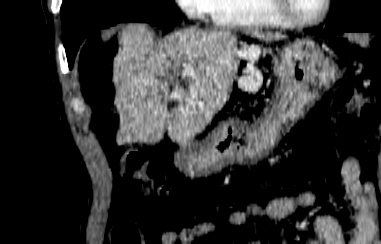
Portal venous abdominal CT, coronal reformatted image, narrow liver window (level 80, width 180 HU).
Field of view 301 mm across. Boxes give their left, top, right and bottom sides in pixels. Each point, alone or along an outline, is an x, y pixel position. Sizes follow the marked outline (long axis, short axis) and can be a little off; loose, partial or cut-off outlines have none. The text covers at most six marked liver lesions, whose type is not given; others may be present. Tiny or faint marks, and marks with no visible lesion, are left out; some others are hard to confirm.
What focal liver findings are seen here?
A hypoattenuating lesion is seen in the liver.
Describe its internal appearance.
Its attenuation is about 70 HU; the adjacent liver is about 95 HU. It is partially enhancing, ranging from about 35 to 100 HU. It may consist of adjoining lesions.
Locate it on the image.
Location on the image: (165, 82).